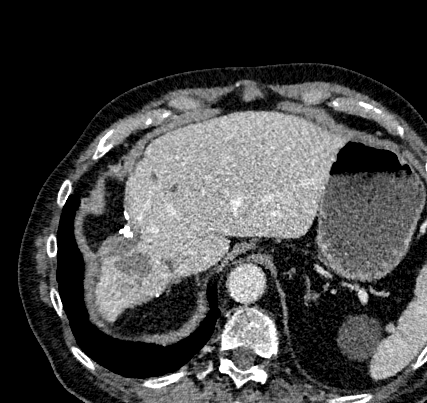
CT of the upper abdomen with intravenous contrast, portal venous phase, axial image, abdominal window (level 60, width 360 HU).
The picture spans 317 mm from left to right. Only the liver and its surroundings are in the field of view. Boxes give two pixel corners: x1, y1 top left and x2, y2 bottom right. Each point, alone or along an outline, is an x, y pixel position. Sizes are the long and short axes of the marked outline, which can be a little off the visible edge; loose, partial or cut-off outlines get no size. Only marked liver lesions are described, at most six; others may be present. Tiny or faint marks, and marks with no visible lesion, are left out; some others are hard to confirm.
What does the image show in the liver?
Three marked liver lesions are seen on this slice. (1) Oval hypoattenuating, poorly enhancing lesion, 28 by 20 mm, in the liver, outline 130,250 138,250 148,254 152,266 152,271 148,275 144,277 130,276 121,272 116,267 116,261 119,256. (2) Hypoattenuating focal lesion, in the liver, at (174, 187). It is larger on the slices above. (3) Hypoattenuating lesion, 4 mm, in the liver, outline 152,175 155,175 155,178 153,178. At this size, lesion 3 is too small to characterize.
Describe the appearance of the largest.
Lesion 1 is hypoattenuating to the liver parenchyma by about 60 HU (60 versus 120 HU). It is well circumscribed.